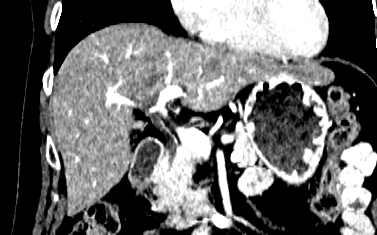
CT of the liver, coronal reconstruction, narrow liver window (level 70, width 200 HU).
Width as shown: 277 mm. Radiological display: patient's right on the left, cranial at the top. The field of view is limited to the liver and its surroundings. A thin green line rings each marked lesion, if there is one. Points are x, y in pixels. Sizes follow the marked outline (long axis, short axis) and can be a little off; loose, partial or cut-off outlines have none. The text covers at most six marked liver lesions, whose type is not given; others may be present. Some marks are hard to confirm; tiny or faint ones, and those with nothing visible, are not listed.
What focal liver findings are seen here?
No marked lesion here.